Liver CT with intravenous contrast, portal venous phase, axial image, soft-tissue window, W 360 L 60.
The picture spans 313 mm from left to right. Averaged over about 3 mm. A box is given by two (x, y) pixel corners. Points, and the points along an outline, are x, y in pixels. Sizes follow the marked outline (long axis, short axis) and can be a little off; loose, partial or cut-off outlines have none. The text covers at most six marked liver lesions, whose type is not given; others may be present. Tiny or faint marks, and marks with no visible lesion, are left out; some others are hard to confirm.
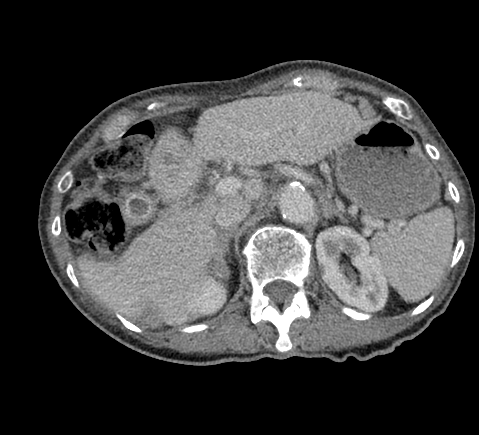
- Findings: This slice shows a hypoattenuating focal lesion in the right hepatic lobe, toward the front. It is larger on the slices above.
- Appearance: It measures about 75 HU against about 95 HU in the liver around it.
- Position: It lies at (174, 160).
- Impression: Hypoattenuating focal lesion in the right hepatic lobe.